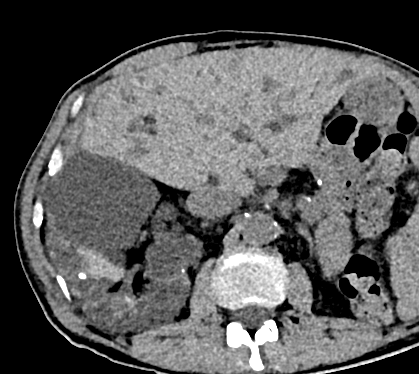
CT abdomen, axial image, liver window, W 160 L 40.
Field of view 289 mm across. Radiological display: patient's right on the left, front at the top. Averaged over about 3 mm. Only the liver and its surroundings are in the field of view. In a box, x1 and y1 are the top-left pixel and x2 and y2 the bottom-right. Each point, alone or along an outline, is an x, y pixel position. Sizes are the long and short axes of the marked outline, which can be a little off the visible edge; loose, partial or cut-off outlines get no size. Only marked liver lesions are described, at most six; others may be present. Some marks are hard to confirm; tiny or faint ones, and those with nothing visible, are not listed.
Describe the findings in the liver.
There are six marked areas on this slice; they are parts of three liver lesions. (1a) Hypoattenuating part, in the left hepatic lobe, at (280, 121). (1b) Hypoattenuating part in the liver, at (147, 123). (1c) Hypoattenuating part, 9 by 7 mm, in the left liver lobe, within x1=263 y1=78 x2=272 y2=90. (1d) 8 mm hypoattenuating part in the left hepatic lobe, within x1=234 y1=127 x2=244 y2=137. (2) 8 mm hypoattenuating lesion in the liver, within x1=208 y1=175 x2=218 y2=185. (3) Hypoattenuating focal lesion, 6 mm, in the left liver lobe, within x1=343 y1=70 x2=350 y2=77. Lesion 2 is too small to characterize.
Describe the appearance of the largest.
Part 1a measures about 25 HU against about 60 HU in the liver around it.